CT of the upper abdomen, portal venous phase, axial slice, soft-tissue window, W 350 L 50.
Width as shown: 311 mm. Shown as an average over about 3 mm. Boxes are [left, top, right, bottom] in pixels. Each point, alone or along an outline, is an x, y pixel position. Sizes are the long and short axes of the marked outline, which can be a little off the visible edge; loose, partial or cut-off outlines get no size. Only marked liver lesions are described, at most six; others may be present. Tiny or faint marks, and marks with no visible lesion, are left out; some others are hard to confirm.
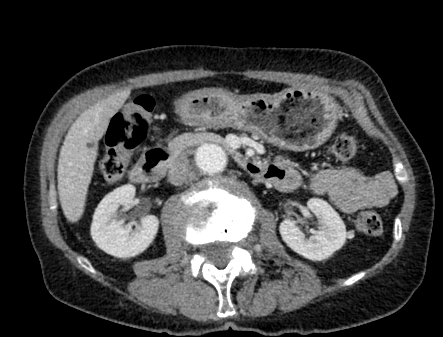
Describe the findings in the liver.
Hypoattenuating lesion in the right liver lobe, about 6 mm. At this size it is too small to characterize.
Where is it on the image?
Its outline runs through 87,142 93,142 94,146 92,148 88,148 86,146.